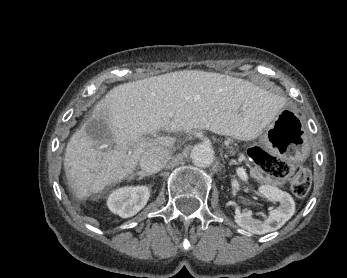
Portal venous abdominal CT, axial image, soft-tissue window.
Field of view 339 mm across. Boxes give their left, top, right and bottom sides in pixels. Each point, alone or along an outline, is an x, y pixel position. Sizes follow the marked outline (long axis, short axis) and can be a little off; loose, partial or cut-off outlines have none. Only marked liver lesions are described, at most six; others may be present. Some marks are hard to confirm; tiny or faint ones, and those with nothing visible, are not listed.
- Findings: A hypoattenuating, poorly enhancing mass lesion is seen in the right lobe.
- Appearance: It measures about 40 HU against about 100 HU in the liver around it.
- Position: (98, 129).
- Impression: Hypoattenuating, poorly enhancing mass lesion in the right lobe on this slice.